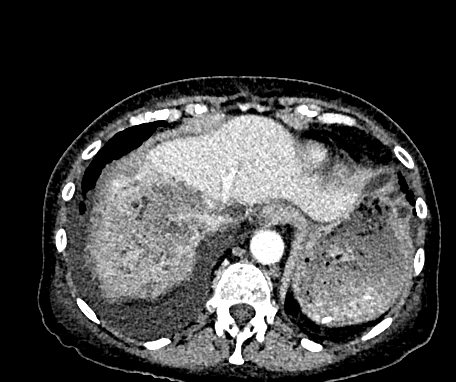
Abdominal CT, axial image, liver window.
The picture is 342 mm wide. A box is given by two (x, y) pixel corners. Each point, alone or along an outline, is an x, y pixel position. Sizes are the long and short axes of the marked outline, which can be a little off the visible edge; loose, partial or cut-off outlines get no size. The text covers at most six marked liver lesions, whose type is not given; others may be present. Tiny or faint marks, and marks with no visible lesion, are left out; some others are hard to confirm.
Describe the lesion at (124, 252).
Hypoattenuating focal lesion in the right hepatic lobe.
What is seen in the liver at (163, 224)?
Large faintly hypoattenuating mass mostly in the right hepatic lobe. It measures about 50 HU against about 65 HU in the liver around it.